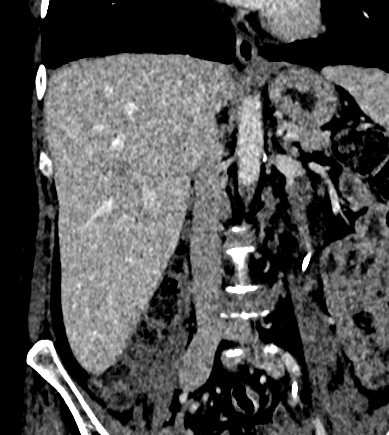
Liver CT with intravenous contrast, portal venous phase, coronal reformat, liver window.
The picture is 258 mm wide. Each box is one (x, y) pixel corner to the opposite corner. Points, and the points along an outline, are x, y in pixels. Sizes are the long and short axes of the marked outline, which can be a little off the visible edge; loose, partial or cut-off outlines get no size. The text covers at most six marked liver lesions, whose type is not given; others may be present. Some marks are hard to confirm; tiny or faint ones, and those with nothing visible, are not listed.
- Findings: An ovoid hypoattenuating focal lesion is seen in the right hepatic lobe; it measures about 13 x 10 mm on this plane.
- Appearance: It is hypoattenuating to the liver parenchyma by about 20 HU (75 versus 95 HU).
- Position: Its bounding box is (111, 161) to (130, 175).
- Impression: Ovoid hypoattenuating focal lesion in the right hepatic lobe, up to 1.3 cm here.